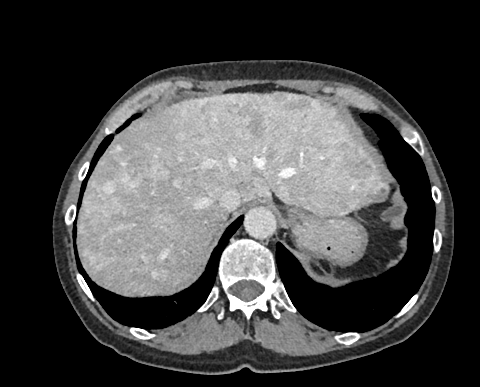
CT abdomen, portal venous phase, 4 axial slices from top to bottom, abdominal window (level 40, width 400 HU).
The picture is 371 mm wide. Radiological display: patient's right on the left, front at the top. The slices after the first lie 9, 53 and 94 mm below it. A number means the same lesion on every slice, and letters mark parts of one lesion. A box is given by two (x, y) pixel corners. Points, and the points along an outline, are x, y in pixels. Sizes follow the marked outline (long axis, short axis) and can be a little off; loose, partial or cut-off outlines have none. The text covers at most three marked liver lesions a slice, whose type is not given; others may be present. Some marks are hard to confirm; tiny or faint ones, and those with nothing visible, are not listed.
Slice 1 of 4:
There are at least six marked areas on this slice; they are parts of at least five liver lesions. (1) Faintly hypoattenuating mass lesion, in the left liver lobe, at (350, 163). (2a) Lobulated hypoattenuating part, 29 x 15 mm overall, in the left lobe, within (239, 104)-(263, 137). (3) Hypoattenuating lesion, in the left lobe, subcapsular, at (293, 103). This slice passes near its upper end. Lesion 1 measures about 115 HU against about 130 HU in the liver around it.
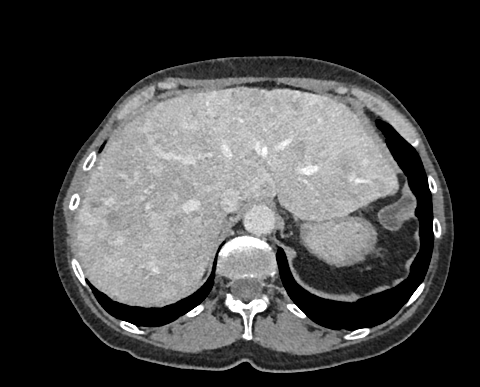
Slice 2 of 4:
At least five marked liver lesions are seen on this slice. (3) Lobulated hypoattenuating lesion in the left liver lobe, subcapsular, at (280, 100). (1) Lesion in the left liver lobe, at (344, 165). (4) 11 x 10 mm round hypoattenuating lesion in the right hepatic lobe, within (107, 212)-(119, 224). Lesion 3 measures about 115 HU against about 135 HU in the liver around it. It may consist of adjoining lesions.
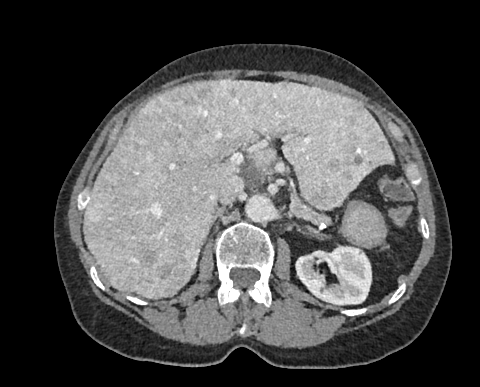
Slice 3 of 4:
There are five marked areas on this slice; they are parts of four liver lesions. (5) Hypoattenuating mass, in the right hepatic lobe, toward the back, at (175, 269). (1a) Hypoattenuating part, in the left lobe, at (351, 147). (6) Slightly hypoattenuating lesion in the right lobe, at (108, 233). Lesion 5 is hypoattenuating to the liver parenchyma by about 20 HU (100 versus 120 HU). It may consist of adjoining lesions.
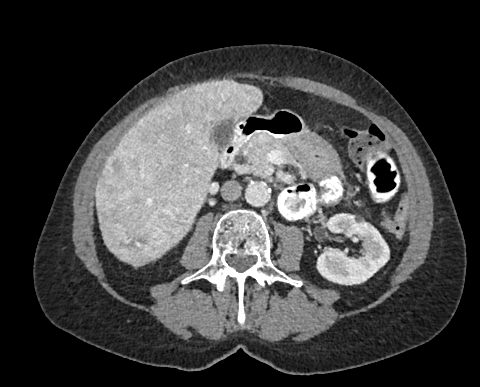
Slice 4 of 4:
Three focal liver lesions are marked on this slice. (7) Faintly hypoattenuating mass in the liver, at (174, 137). (5) Hypoattenuating focal lesion in the right lobe, toward the back, at (141, 239). This slice passes near its lower end. (8) Hypoattenuating focal lesion, 11 x 9 mm, in the right liver lobe, within (111, 159)-(122, 171). Lesion 7's attenuation is about 115 HU; the adjacent liver is about 130 HU.
Impression: More than 15 liver lesions are marked in the scan in both lobes.